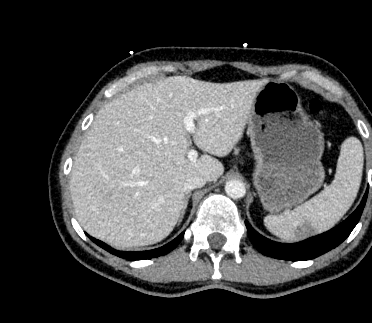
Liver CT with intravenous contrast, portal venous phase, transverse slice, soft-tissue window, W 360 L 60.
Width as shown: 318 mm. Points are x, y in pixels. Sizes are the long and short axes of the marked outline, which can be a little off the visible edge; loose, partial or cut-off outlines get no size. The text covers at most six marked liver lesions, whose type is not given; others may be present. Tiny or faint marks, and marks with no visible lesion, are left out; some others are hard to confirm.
This slice shows a hypoattenuating lesion in the right liver lobe. It is larger on the slices below. Position: (108, 193).